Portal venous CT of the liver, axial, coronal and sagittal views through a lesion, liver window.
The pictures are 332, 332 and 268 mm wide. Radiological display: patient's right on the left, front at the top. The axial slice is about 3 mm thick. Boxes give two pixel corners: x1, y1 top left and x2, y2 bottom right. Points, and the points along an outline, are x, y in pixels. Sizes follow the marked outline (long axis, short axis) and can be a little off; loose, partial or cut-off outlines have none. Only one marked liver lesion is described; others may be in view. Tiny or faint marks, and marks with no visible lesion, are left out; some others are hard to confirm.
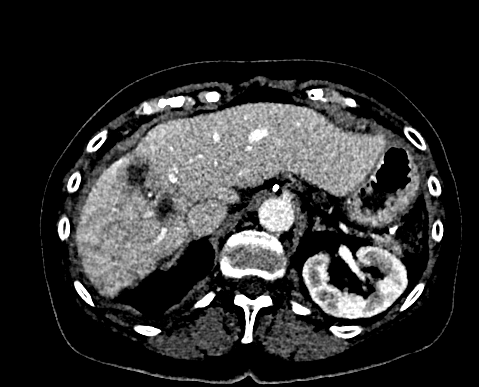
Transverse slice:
Hypoattenuating focal lesion in the right lobe, about 16 x 12 mm. Its attenuation is about 30 HU; the adjacent liver is about 95 HU. Location on the image: x1=157 y1=198 x2=173 y2=219.
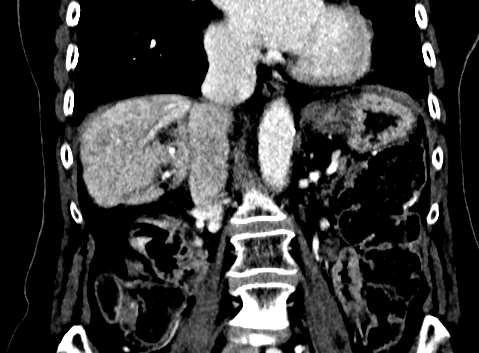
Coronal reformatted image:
14 x 12 mm. Its bounding box is x1=157 y1=127 x2=173 y2=143.
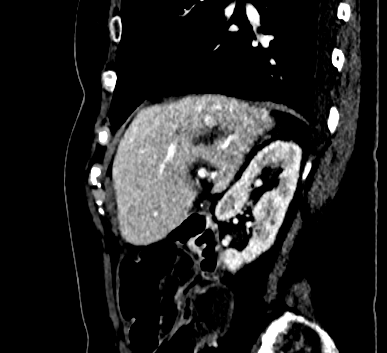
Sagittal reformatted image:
Position: (210, 136).
Summary: Hypoattenuating focal lesion in the right lobe.